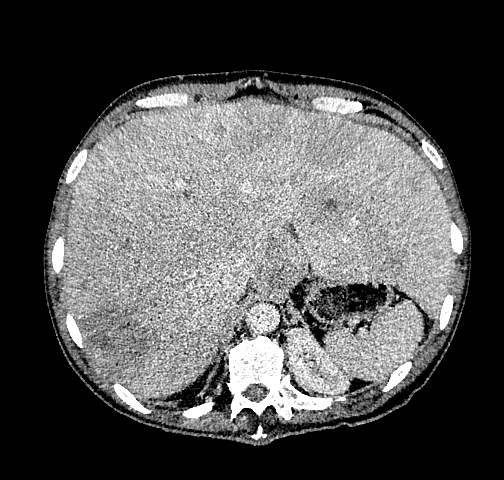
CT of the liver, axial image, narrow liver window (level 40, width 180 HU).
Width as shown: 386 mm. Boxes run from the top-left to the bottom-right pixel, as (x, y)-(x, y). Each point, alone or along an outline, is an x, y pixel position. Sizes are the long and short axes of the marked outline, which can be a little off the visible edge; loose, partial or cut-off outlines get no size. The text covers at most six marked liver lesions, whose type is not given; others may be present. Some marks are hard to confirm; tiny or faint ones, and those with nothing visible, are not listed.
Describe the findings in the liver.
This slice shows at least five marked liver lesions. (1) Faintly hypoattenuating mass lesion, 5.7 x 5.0 cm, in the right hepatic lobe, toward the back, outline (108, 301) (119, 305) (126, 305) (131, 307) (137, 321) (145, 327) (151, 334) (150, 348) (144, 359) (139, 364) (130, 364) (117, 368) (110, 368) (105, 364) (104, 353) (100, 350) (93, 348) (88, 342) (88, 334) (81, 327) (81, 320) (97, 306). (2) Large lobulated mildly hypoattenuating lesion in the left hepatic lobe, at (330, 206). (3) Heterogeneous mass in the liver, at (279, 267). (4) Round faintly hypoattenuating lesion, 3.9 x 3.3 cm, in the left lobe, outline (315, 126) (321, 126) (326, 129) (341, 127) (352, 133) (354, 136) (355, 142) (348, 154) (331, 167) (324, 167) (314, 163) (306, 153) (306, 147) (310, 138) (310, 132). (5) Hypoattenuating lesion in the right lobe, at (127, 244). This slice passes near its lower end.
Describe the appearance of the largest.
Lesion 1 measures about 45 HU against about 60 HU in the liver around it.